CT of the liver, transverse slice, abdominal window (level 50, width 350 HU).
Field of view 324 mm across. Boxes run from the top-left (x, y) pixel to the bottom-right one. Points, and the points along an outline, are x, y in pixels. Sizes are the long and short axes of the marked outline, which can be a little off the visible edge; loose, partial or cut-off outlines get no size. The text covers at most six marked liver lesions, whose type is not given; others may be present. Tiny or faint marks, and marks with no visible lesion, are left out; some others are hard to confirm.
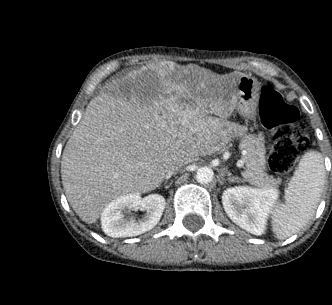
- Findings: Hypoattenuating mass lesion mainly in the left lobe, about 123 by 38 mm overall.
- Appearance: Its attenuation is about 50 HU; the adjacent liver is about 85 HU. Its outline is notched, as when neighboring lesions touch.
- Position: Its edge follows 167,64 171,69 196,69 217,78 229,79 231,88 226,94 216,98 195,97 194,105 184,108 178,105 177,98 191,94 179,83 166,82 168,95 148,106 133,104 106,91 107,86 117,80 145,69 160,70.
- Impression: Hypoattenuating mass lesion mainly in the left lobe, 12.3 cm on this slice.